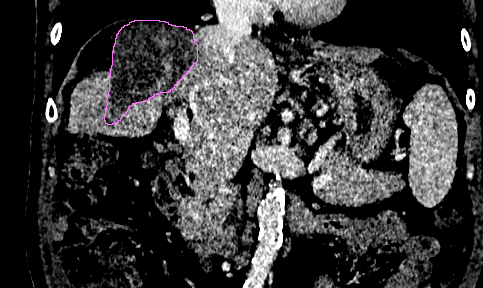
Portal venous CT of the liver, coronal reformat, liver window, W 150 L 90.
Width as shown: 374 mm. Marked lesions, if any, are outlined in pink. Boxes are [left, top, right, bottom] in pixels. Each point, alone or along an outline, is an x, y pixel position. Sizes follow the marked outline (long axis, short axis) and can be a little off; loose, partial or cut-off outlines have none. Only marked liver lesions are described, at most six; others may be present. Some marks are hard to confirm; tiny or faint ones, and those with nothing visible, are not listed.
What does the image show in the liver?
This plane shows a hypoattenuating, poorly enhancing mass lesion in the right liver lobe, subcapsular, about 96 by 59 mm.
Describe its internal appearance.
It measures about 40 HU against about 90 HU in the liver around it.